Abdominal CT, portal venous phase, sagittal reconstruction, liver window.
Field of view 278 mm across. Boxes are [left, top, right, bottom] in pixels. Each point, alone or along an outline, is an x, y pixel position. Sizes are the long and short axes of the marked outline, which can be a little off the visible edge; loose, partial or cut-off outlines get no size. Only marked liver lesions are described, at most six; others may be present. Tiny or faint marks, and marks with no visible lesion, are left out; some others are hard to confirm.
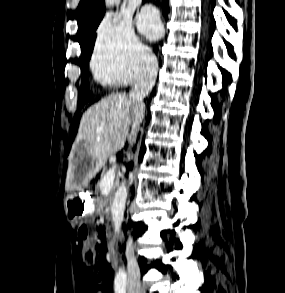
- Findings: A hypoattenuating mass lesion is seen mainly in the left lobe; it measures about 43 x 25 mm on this plane.
- Appearance: It is hypoattenuating to the liver parenchyma by about 35 HU (80 versus 115 HU).
- Position: Its bounding box is [70, 141, 95, 183].
- Impression: Hypoattenuating mass lesion, 4.3 cm, mainly in the left lobe.